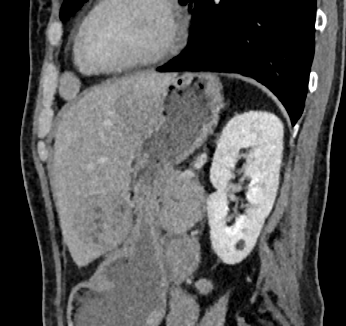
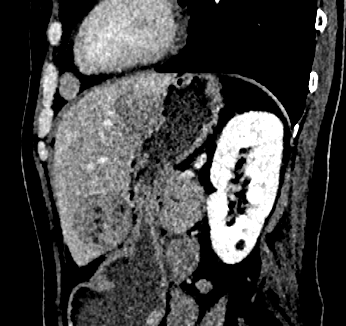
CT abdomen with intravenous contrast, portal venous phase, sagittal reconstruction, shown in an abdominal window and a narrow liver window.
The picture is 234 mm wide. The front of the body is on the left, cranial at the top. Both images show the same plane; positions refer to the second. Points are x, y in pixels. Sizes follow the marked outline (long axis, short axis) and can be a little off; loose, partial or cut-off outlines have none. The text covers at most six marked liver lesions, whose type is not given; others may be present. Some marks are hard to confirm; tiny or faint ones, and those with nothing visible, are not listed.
Description: Two focal liver lesions are marked on this plane. (1) Hypoattenuating lesion, 41 by 38 mm, in the left lobe, at (103, 220). (2) 33 by 30 mm round hypoattenuating lesion in the left hepatic lobe, at (137, 111). Lesion 1 measures about 70 HU against about 90 HU in the liver around it.
IMPRESSION: Multiple liver lesions in the left lobe, up to 4.1 cm here.